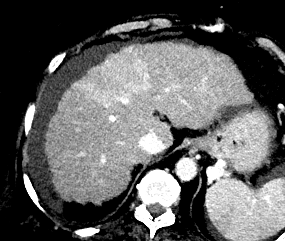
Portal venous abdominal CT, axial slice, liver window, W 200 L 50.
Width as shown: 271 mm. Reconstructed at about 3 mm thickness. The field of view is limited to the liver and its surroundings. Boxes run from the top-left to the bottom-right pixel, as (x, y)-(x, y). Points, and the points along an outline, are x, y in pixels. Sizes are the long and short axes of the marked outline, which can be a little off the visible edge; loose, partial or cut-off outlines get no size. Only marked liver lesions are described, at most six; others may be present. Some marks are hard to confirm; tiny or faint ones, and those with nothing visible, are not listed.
- Findings: This slice shows a slightly hyperattenuating mass in the liver, about 68 x 47 mm.
- Appearance: Its attenuation is about 100 HU; the adjacent liver is about 85 HU.
- Position: (80, 49)-(149, 105).
- Impression: Slightly hyperattenuating mass in the liver, up to 6.8 cm here.